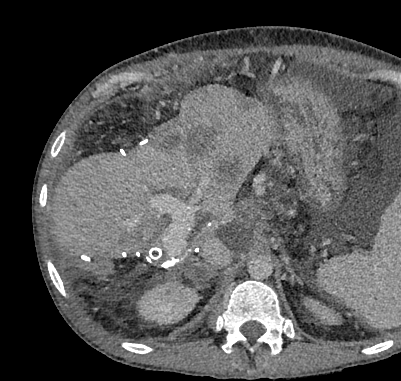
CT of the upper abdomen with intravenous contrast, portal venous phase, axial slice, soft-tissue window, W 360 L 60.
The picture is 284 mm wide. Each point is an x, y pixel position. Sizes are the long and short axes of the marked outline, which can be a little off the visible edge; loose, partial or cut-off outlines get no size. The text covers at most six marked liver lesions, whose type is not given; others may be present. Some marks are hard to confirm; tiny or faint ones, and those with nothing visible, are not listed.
Description: Three marked liver lesions are seen on this slice. (1) Poorly enhancing, hypoattenuating lesion, 45 x 23 mm, in the liver, at (200, 141). (2) Round poorly enhancing, hypoattenuating lesion mainly in the left lobe, at (228, 171). This slice passes near its lower end. (3) Rounded hypoattenuating, poorly enhancing lesion, 10 x 8 mm, in the left lobe, at (245, 104). Lesion 1 is hypoattenuating to the liver parenchyma by about 35 HU (45 versus 80 HU).
Summary: Multiple liver lesions, up to 4.5 cm here. All are hypoattenuating to the liver.